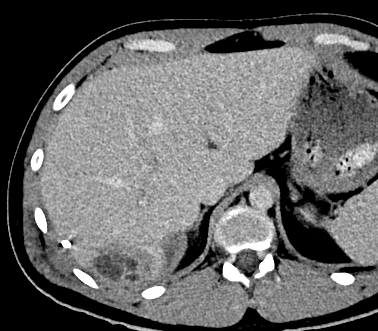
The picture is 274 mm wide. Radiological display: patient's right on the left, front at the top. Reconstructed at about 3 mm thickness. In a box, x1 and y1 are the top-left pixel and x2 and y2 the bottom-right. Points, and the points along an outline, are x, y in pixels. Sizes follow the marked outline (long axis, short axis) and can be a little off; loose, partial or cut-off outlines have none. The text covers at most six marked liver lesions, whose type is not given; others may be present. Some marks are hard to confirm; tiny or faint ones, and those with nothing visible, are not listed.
Abdominal CT, axial image, liver window.
Two marked liver lesions are seen on this slice. (1) 40 x 28 mm ovoid hypoattenuating mass lesion in the right lobe, posteriorly, within x1=94 y1=242 x2=148 y2=280. (2) Ovoid hypoattenuating lesion, 27 x 18 mm, in the right hepatic lobe, toward the back, subcapsular, within x1=162 y1=232 x2=186 y2=268. Lesion 1 measures about 45 HU against about 75 HU in the liver around it.